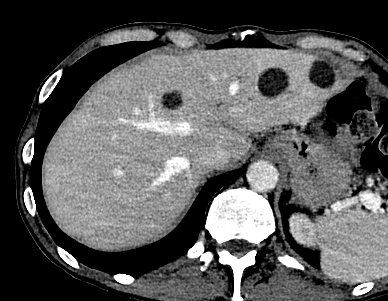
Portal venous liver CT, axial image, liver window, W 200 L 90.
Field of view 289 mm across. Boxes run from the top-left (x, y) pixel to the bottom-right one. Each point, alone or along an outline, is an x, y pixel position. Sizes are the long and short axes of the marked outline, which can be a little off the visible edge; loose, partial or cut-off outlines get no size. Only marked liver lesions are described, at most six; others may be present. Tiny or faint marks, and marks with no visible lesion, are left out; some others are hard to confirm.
On this image: Three focal liver lesions are marked on this slice. (1) 2.3 x 2.0 cm rounded hypoattenuating focal lesion in the left hepatic lobe, outline 269,69 280,69 285,73 287,77 287,85 284,90 274,96 264,95 259,88 259,79 261,75. (2) 2.3 x 1.9 cm hypoattenuating focal lesion in the left lobe, outline 315,59 325,59 329,63 329,68 333,72 333,82 330,86 318,87 308,80 308,70 311,63. (3) Rounded hypoattenuating focal lesion, 1.5 x 1.3 cm, in the liver, outline 171,92 177,92 180,95 181,103 175,108 166,107 163,104 163,96. Lesion 1 is hypoattenuating to the liver parenchyma by about 105 HU (10 versus 115 HU). It is well circumscribed.
Conclusion: Multiple liver lesions, up to 2.3 cm here. All are hypoattenuating to the liver.